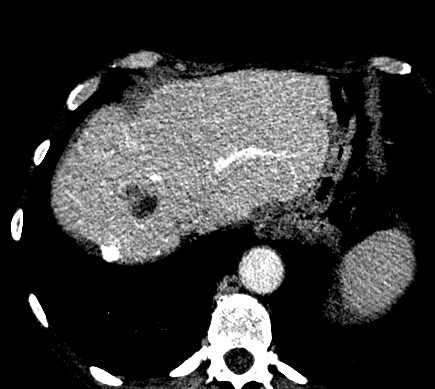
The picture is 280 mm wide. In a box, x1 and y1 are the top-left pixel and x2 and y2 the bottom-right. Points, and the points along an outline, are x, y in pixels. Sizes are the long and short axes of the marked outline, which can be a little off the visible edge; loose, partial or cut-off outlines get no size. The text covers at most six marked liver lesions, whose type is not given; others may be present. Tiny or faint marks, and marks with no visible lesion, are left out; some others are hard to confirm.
Abdominal CT with intravenous contrast, portal venous phase, transverse slice, narrow liver window (level 100, width 150 HU).
Two focal liver lesions are marked on this slice. (1) 23 x 18 mm ovoid hypoattenuating lesion in the liver, within x1=124 y1=187 x2=157 y2=217. (2) Hyperattenuating lesion, in the right hepatic lobe, at (109, 256). This slice passes near its upper end. Lesion 1 measures about 60 HU against about 115 HU in the liver around it. It enhances only in part, measuring from about 30 to 95 HU.